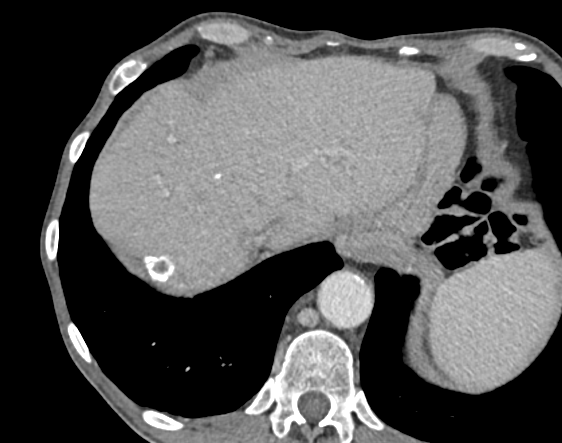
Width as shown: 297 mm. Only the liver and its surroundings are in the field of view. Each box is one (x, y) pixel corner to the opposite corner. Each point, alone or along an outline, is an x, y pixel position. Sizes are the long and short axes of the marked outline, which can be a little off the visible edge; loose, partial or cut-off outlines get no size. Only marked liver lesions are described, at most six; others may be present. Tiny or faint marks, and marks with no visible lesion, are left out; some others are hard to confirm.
CT of the liver, portal venous phase, axial slice, abdominal window (level 40, width 400 HU).
{"findings": "There is a hyperattenuating focal lesion in the right liver lobe, subcapsular.", "appearance": "It measures about 175 HU against about 85 HU in the liver around it. It contains markedly hyperattenuating material (over 500 HU) at (156, 276).", "position": "(157, 271).", "impression": "Hyperattenuating focal lesion in the right liver lobe."}